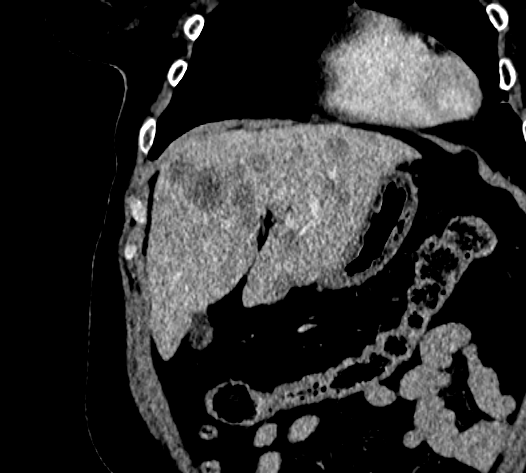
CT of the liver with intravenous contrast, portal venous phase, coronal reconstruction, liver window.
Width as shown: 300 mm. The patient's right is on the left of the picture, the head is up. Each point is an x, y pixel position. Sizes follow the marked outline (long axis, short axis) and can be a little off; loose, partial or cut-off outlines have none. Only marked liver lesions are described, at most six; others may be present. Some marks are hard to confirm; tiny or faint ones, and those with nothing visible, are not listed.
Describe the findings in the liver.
This plane shows at least six marked areas, which belong to at least five liver lesions. (1a) Hypoattenuating part in the liver, 6.0 x 2.4 cm overall, at (207, 189). (1b) Faintly hypoattenuating part in the liver, at (260, 163). (2) 1.3 x 1.1 cm round hypoattenuating lesion in the left liver lobe, at (338, 147). (3) 1.4 x 1.0 cm hypoattenuating lesion in the liver, subcapsular, at (284, 282). (4) Hypoattenuating focal lesion, in the left hepatic lobe, at (288, 239). (5) Hypoattenuating lesion in the left lobe, at (336, 191). This plane passes near its edge.
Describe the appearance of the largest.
Part 1a's attenuation is about 55 HU; the adjacent liver is about 80 HU. Its outline is notched, as when neighboring lesions touch.